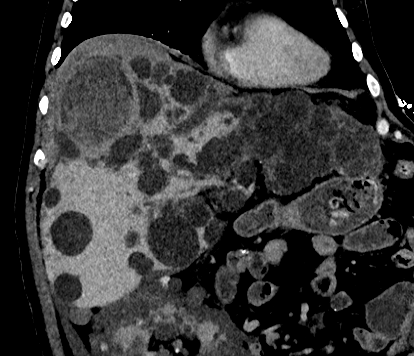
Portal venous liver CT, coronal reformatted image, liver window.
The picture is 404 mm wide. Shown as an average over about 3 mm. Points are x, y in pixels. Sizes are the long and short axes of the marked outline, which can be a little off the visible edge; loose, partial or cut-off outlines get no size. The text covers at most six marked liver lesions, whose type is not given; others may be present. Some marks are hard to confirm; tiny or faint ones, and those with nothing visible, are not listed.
- Findings: There are 12 marked areas on this plane; they are parts of two liver lesions. (1a) Large hypoattenuating part, mainly in the left lobe, at (285, 142). (1b) 116 by 61 mm hypoattenuating part mainly in the right lobe, at (99, 91). (1c) Large lobulated hypoattenuating part, mostly in the left hepatic lobe, at (172, 234). (1d) Hypoattenuating part, 45 by 40 mm, in the right lobe, at (71, 232). (2) Round hypoattenuating lesion, 31 by 30 mm, in the right hepatic lobe, at (66, 288). (1e) Hypoattenuating part, 37 by 22 mm, in the liver, at (149, 99).
- Appearance: Part 1a measures about 15 HU against about 65 HU in the liver around it. It could be a cluster of lesions or two adjacent lesions that have merged.
- Impression: Multiple liver lesions in both lobes. All are hypoattenuating to the liver.